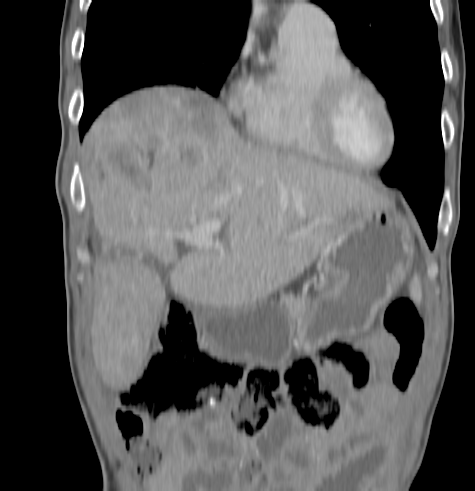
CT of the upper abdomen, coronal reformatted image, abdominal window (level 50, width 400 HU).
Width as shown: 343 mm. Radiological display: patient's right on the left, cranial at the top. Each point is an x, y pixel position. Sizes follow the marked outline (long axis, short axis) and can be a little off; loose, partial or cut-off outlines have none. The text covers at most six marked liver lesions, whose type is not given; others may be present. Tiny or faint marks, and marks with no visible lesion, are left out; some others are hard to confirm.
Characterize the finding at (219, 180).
Hypoattenuating focal lesion in the left hepatic lobe. It measures about 75 HU against about 95 HU in the liver around it.
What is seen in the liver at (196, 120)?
Large hypoattenuating mass in the liver, abutting the liver capsule. It measures about 70 HU against about 90 HU in the liver around it. Its outline is notched, as when neighboring lesions touch.